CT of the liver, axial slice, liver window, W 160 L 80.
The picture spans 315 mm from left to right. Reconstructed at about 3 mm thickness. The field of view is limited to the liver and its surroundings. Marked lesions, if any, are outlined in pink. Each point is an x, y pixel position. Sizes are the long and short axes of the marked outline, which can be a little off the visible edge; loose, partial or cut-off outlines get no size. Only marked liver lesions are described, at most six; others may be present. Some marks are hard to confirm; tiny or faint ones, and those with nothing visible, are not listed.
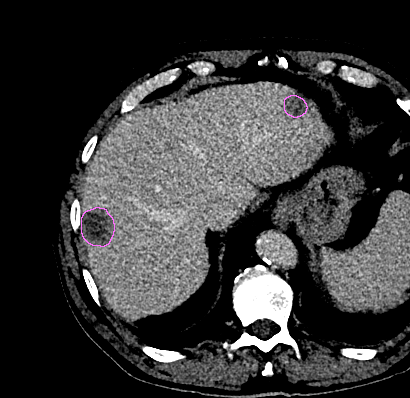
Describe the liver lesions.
Two marked liver lesions are seen on this slice. (1) Round hypoattenuating lesion, 30 x 25 mm, in the right liver lobe, at (97, 226). (2) 18 x 15 mm round hypoattenuating lesion in the left lobe, at (294, 106).
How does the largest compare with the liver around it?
Lesion 1 is hypoattenuating to the liver parenchyma by about 45 HU (40 versus 85 HU).